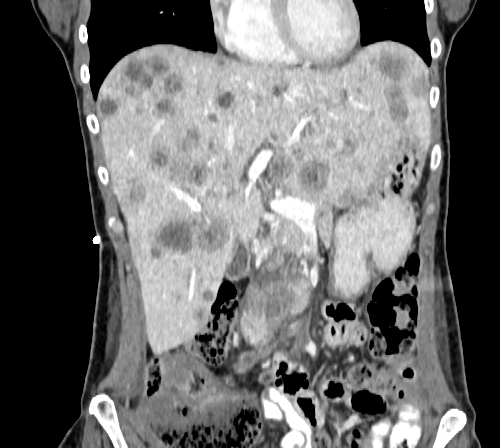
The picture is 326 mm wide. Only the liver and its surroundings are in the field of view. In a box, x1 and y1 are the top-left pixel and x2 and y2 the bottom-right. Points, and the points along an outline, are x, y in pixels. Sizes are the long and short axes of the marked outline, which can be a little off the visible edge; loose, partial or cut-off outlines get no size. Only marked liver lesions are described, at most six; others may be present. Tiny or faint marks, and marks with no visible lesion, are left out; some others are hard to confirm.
CT abdomen, portal venous phase, coronal reconstruction, abdominal window (level 50, width 350 HU).
On this image: More than 12 liver lesions are marked on this plane. (1a) Hypoattenuating part, 54 by 25 mm, mostly in the right hepatic lobe, outline 178,216 202,216 203,218 216,216 221,218 227,225 229,238 223,247 212,252 207,250 165,252 161,257 152,257 150,248 155,232 162,225 171,221 172,218. (2) Hypoattenuating mass lesion, 48 by 34 mm overall, in the right hepatic lobe, outline 153,53 163,55 171,73 181,78 181,89 173,97 177,110 175,116 158,114 155,107 160,93 158,86 140,89 135,93 126,91 127,85 122,73 125,62 130,57. (3a) Hypoattenuating part, in the liver, at (290, 168). (4) Hypoattenuating lesion in the left lobe, at (386, 61). (3b) Lobulated hypoattenuating part, 40 by 18 mm overall, in the right lobe, outline 156,149 167,149 172,161 179,161 180,159 202,161 208,170 205,181 201,185 186,185 174,178 169,165 155,167 152,165 150,156. (3c) Hypoattenuating part, 18 by 9 mm, in the liver, outline 187,129 196,129 198,135 196,139 193,140 187,151 178,151 178,140 184,137. Part 1a is hypoattenuating to the liver parenchyma by about 70 HU (75 versus 145 HU). It enhances only in part, measuring from about 30 to 115 HU.
Impression: Multiple liver lesions in both lobes. All are hypoattenuating to the liver.